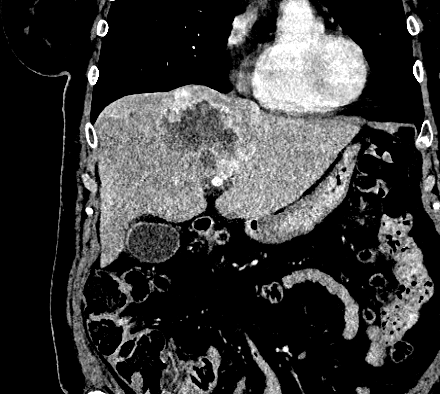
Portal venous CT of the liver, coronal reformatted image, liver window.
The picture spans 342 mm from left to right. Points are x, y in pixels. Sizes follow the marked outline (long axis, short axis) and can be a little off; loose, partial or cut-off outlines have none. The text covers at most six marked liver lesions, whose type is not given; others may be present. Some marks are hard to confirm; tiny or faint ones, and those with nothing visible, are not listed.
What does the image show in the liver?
This plane shows a large lobulated mass lesion with heterogeneous enhancement in the liver.
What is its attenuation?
It is partially enhancing, ranging from about 15 to 110 HU. It may consist of adjoining lesions.
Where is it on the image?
Position: (197, 122).